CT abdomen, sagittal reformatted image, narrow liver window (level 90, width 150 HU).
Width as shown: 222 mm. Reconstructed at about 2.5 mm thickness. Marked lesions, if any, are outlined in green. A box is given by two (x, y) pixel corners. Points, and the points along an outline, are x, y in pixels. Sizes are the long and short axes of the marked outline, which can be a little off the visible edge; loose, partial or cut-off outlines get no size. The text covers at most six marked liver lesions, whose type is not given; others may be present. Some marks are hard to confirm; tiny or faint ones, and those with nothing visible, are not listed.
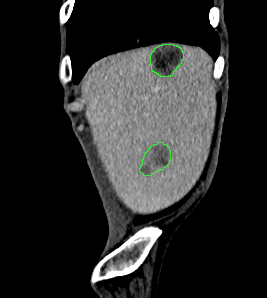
This plane shows two marked liver lesions. (1) 29 by 24 mm round hypoattenuating lesion in the right lobe, at (165, 59). (2) 30 by 20 mm hypoattenuating mass in the right liver lobe, at (158, 156). Lesion 1 is hypoattenuating to the liver parenchyma by about 50 HU (45 versus 95 HU).